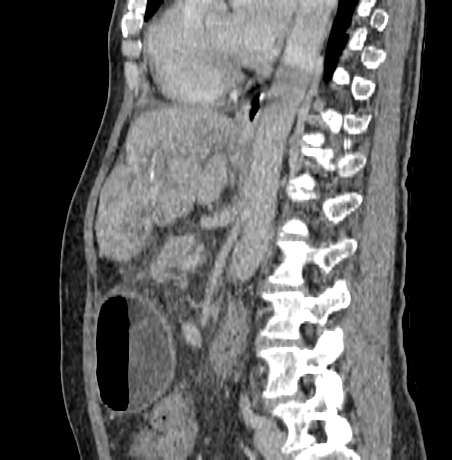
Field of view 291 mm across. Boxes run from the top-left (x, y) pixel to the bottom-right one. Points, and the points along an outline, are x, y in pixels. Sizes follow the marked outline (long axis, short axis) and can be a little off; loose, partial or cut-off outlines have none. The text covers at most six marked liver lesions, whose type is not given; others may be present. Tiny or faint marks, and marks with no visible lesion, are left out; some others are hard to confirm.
CT abdomen, portal venous phase, sagittal reformat, soft-tissue window.
{"findings": "One marked liver lesion appears as two separate parts on this plane. (1a) Part with heterogeneous enhancement mostly in the left hepatic lobe, at (159, 168). (1b) Lobulated hypoattenuating part in the left lobe, at (137, 224).", "appearance": "Part 1a ranges from about 45 to 115 HU. It may consist of adjoining lesions."}